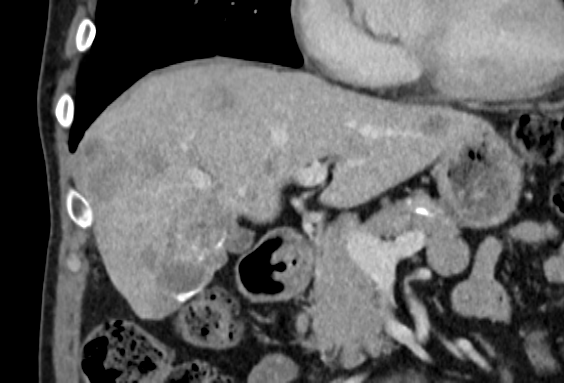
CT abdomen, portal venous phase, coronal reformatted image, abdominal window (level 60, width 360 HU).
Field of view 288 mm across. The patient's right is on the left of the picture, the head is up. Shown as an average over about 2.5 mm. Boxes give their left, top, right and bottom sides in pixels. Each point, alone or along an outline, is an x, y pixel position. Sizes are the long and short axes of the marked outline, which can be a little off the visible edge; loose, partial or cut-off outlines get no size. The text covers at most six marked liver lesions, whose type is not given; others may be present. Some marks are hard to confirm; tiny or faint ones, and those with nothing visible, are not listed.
There are five marked areas on this plane; they are parts of four liver lesions. (1a) Large lobulated hypoattenuating part, in the right lobe, subcapsular, at (192, 250). (1b) Hypoattenuating part, 45 x 30 mm overall, in the right liver lobe, outline (91, 139) (101, 139) (109, 143) (131, 160) (139, 150) (155, 148) (168, 165) (163, 171) (150, 177) (143, 175) (138, 166) (134, 165) (122, 178) (120, 187) (113, 196) (108, 200) (99, 200) (86, 189) (85, 183) (91, 164) (82, 152) (84, 145). (2) Oval hypoattenuating lesion, 16 x 11 mm, in the left lobe, within left=420, top=115, right=449, bottom=134. (3) Round hypoattenuating focal lesion, in the liver, at (221, 99). This plane passes near its edge. (4) Hypoattenuating focal lesion, 5 mm, in the liver, within left=266, top=162, right=272, bottom=171. At this size, lesion 4 is too small to characterize. Part 1a measures about 75 HU against about 100 HU in the liver around it. It enhances unevenly, from about 45 to 110 HU. It could be a cluster of lesions or two adjacent lesions that have merged.